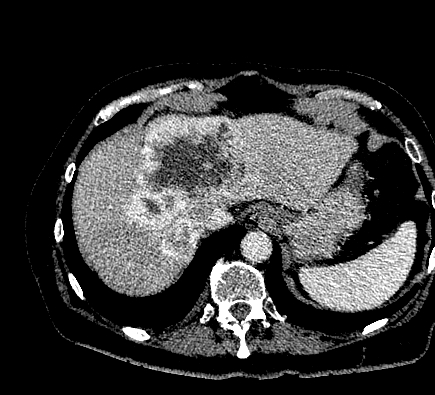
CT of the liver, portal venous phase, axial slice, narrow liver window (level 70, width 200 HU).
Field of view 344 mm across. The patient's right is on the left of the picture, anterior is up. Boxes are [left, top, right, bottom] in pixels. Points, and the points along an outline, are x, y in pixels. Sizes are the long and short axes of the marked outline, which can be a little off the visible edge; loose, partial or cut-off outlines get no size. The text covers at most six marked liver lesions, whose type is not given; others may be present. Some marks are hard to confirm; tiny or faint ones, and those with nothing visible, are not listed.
FINDINGS: One marked liver lesion appears as two separate parts on this slice. (1a) Large lobulated heterogeneously enhancing part in the liver, at (187, 158). (1b) Heterogeneously enhancing part, mainly in the right lobe, at (178, 240). Part 1a enhances only in part, measuring from about 10 to 135 HU. Its outline is notched, as when neighboring lesions touch.